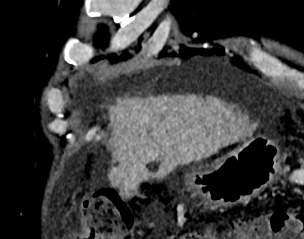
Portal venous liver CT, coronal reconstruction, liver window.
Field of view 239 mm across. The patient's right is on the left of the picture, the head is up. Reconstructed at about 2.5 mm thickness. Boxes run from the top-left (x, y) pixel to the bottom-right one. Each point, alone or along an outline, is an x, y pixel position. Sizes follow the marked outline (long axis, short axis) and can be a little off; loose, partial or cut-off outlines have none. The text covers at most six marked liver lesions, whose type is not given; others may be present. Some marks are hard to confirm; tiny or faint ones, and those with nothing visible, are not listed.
On this image: Round hypoattenuating focal lesion in the left lobe, about 1.1 x 1.0 cm. It measures about 25 HU against about 95 HU in the liver around it. Its margin is well defined. Position: (146, 160) to (159, 172).
Summary: Round hypoattenuating focal lesion in the left lobe, 1.1 cm on this plane.